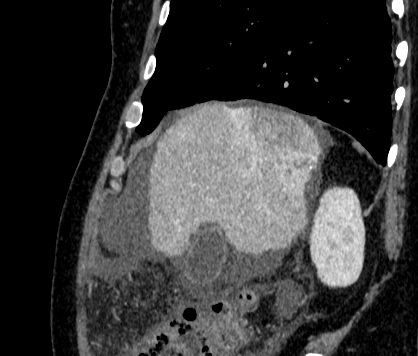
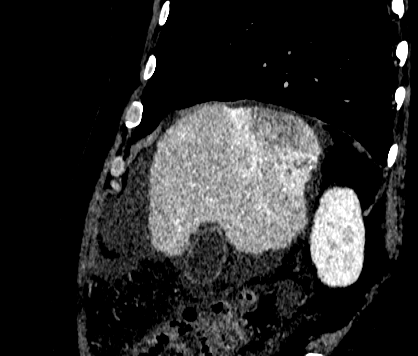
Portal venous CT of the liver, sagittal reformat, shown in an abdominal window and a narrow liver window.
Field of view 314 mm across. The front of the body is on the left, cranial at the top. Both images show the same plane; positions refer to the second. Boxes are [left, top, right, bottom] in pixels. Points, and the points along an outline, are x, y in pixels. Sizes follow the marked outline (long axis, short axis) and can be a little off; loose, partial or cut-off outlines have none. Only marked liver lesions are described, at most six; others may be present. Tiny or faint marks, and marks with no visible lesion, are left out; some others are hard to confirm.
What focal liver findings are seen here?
This plane shows a large hypoattenuating lesion in the right liver lobe.
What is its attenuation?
It measures about 95 HU against about 130 HU in the liver around it. It shows heterogeneous contrast enhancement, from about 65 to 140 HU.
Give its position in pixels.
It lies at (287, 141).